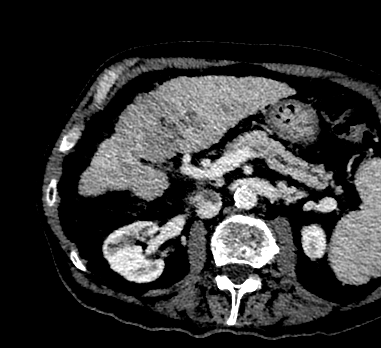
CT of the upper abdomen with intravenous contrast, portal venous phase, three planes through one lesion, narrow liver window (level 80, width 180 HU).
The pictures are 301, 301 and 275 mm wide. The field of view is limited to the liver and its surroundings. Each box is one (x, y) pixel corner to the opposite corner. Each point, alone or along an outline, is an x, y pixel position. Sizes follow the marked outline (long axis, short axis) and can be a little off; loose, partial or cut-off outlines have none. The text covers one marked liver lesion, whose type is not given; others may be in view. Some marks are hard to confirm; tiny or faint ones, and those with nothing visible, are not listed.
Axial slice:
A hypoattenuating lesion is seen in the liver. It is hypoattenuating to the liver parenchyma by about 25 HU (70 versus 95 HU). Position: (189, 120).
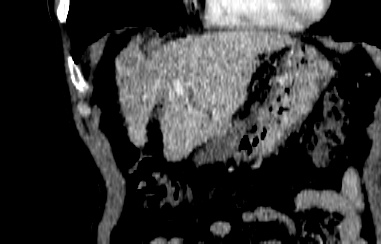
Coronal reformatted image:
It lies at (190, 101).
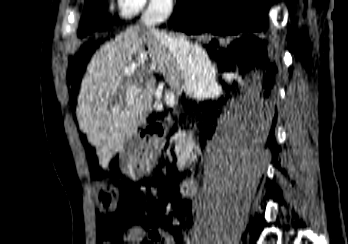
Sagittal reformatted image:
Position: (119, 101).
IMPRESSION: Hypoattenuating lesion in the liver.